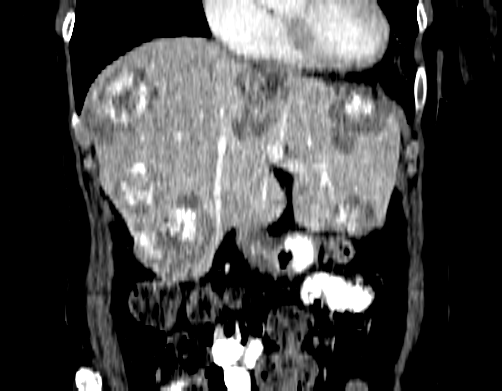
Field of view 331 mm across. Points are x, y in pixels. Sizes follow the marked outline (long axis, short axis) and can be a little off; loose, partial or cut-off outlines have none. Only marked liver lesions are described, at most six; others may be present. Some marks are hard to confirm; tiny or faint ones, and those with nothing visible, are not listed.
Abdominal CT, portal venous phase, coronal reformat, liver window, W 200 L 100.
Description: At least five marked liver lesions are seen on this plane. (1) Large lobulated mass lesion with heterogeneous contrast enhancement, in the liver, at (175, 240). (2) Heterogeneously enhancing lesion, 57 by 38 mm, in the liver, at (123, 95). (3) 58 by 36 mm hypoattenuating mass in the left liver lobe, at (263, 85). (4) Lesion with heterogeneous enhancement, 50 by 40 mm, in the left lobe, subcapsular, at (357, 112). (5) Lesion with heterogeneous enhancement, 31 by 26 mm, in the left lobe, at (354, 214). Lesion 1's values run from about 85 to 200 HU. It could be a cluster of lesions or two adjacent lesions that have merged.
IMPRESSION: Multiple liver lesions.